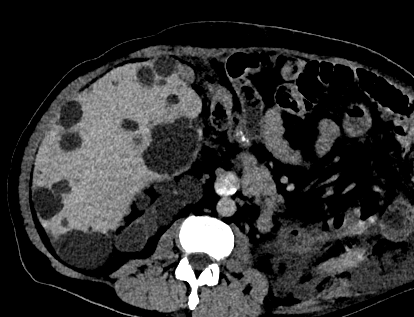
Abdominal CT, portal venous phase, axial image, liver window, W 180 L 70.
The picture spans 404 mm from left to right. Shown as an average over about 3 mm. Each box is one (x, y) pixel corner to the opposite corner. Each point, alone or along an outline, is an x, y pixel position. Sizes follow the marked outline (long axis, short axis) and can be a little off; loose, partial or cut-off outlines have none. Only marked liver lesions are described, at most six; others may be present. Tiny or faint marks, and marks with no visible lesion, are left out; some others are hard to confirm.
- Findings: There are at least nine marked areas on this slice; they are parts of at least four liver lesions. (1a) Large hypoattenuating part, in the liver, at (173, 146). It is larger on the slices above. (1b) Hypoattenuating part in the right liver lobe, posteriorly, at (87, 251). This slice passes near its lower end. (1c) Lobulated hypoattenuating part in the right lobe, at (70, 113). This slice passes near its lower end. (2) Lobulated hypoattenuating focal lesion in the right hepatic lobe, abutting the liver capsule, 43 x 30 mm overall, outline 61,180 66,180 68,182 69,186 68,192 63,193 59,197 61,204 61,210 58,213 53,213 51,216 45,218 37,211 34,203 34,196 36,192 40,189 49,190 52,187 53,184. (1d) Lobulated hypoattenuating part, mainly in the left lobe, at (164, 66). It is larger on the slices above. (1e) Hypoattenuating part, in the liver, at (128, 125). It is larger on the slices above.
- Appearance: Part 1a is hypoattenuating to the liver parenchyma by about 70 HU (5 versus 75 HU).
- Impression: Multiple liver lesions in both lobes. All are hypoattenuating to the liver.